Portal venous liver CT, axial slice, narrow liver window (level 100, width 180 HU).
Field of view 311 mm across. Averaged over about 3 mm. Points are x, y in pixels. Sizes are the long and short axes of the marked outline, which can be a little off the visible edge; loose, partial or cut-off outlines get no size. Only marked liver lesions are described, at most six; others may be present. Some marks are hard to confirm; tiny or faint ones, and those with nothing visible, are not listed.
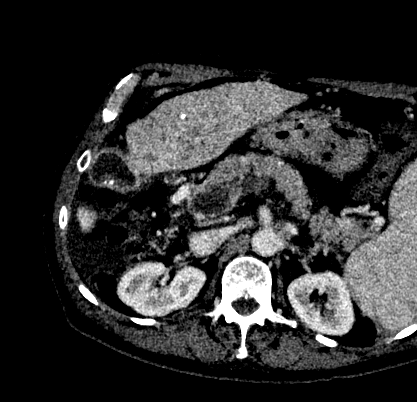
{"findings": "A faintly hypoattenuating lesion is seen in the liver. This slice passes near its lower end.", "appearance": "Its attenuation is about 95 HU; the adjacent liver is about 110 HU.", "position": "(192, 134).", "impression": "Faintly hypoattenuating lesion in the liver."}